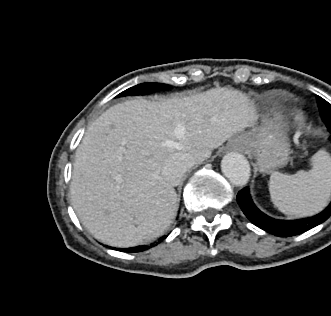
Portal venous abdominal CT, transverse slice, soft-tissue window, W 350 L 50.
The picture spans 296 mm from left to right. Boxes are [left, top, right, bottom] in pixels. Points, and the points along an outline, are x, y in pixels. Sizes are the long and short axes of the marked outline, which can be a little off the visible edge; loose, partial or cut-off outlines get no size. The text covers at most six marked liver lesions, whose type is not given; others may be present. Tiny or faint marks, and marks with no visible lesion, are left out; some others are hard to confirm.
Findings: Two focal liver lesions are marked on this slice. (1) Hypoattenuating lesion, 5 mm, in the right liver lobe, within [110, 124, 114, 128]. (2) 5 mm hypoattenuating lesion in the right hepatic lobe, posteriorly, within [104, 210, 109, 214]. Both are too small to characterize.
Conclusion: Two liver lesions in the right lobe, the largest 5 mm on this slice.